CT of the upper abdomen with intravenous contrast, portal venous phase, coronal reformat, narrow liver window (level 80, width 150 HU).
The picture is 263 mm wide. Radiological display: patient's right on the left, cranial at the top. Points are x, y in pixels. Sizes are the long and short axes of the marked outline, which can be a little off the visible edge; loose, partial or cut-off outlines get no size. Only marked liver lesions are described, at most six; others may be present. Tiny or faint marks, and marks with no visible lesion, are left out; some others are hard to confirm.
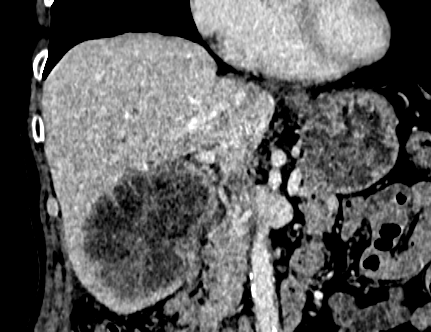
A hypoattenuating mass lesion is seen mainly in the right lobe; it measures about 92 by 72 mm on this plane. Its attenuation is about 45 HU; the adjacent liver is about 95 HU. It is partially enhancing, ranging from about 20 to 75 HU.